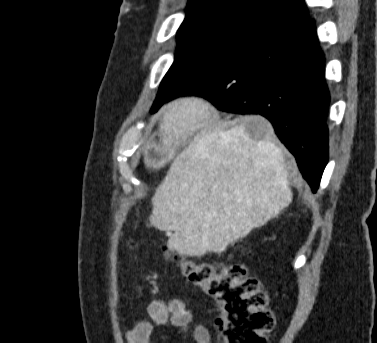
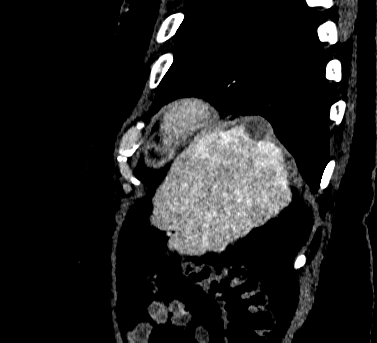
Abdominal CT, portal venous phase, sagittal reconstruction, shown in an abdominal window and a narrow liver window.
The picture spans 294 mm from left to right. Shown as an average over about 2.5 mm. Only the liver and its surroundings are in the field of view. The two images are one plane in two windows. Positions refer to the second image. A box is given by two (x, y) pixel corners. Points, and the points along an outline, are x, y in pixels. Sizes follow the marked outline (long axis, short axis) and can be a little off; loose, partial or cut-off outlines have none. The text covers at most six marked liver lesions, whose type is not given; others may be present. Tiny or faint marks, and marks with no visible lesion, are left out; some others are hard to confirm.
- Findings: There is a round hypoattenuating, poorly enhancing focal lesion in the right liver lobe, toward the back, measuring about 20 by 19 mm.
- Appearance: It measures about 55 HU against about 115 HU in the liver around it.
- Position: It lies within (245, 117)-(268, 140).
- Impression: Round hypoattenuating, poorly enhancing focal lesion in the right liver lobe, up to 2.0 cm here.